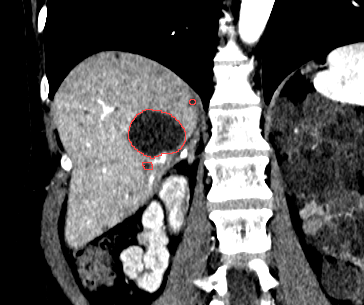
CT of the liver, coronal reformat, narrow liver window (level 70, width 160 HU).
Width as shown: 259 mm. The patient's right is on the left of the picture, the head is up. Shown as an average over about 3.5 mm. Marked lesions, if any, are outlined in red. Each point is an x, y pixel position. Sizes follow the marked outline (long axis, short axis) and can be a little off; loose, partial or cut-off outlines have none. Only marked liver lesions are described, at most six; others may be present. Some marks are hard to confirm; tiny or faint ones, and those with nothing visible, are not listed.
This plane shows three marked liver lesions. (1) Rounded hypoattenuating lesion, 40 x 34 mm, in the right hepatic lobe, at (152, 132). (2) 7 x 5 mm hypoattenuating lesion in the right liver lobe, at (147, 165). (3) Hypoattenuating lesion, 4 mm, in the liver, at (192, 101). Lesions 2 and 3 are too small to characterize. Lesion 1 measures about 10 HU against about 90 HU in the liver around it. It is well circumscribed.